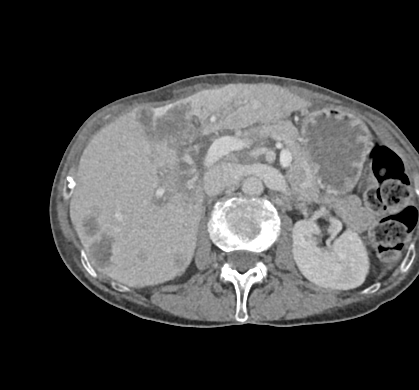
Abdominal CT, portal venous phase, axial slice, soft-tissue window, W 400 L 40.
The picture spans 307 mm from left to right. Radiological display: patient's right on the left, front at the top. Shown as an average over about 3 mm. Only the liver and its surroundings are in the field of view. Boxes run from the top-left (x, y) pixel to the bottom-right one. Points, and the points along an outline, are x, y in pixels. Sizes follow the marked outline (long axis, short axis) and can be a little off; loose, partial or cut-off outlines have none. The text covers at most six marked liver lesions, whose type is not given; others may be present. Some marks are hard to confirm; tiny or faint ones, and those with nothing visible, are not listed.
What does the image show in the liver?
This slice shows four marked liver lesions. (1) 42 x 28 mm poorly enhancing, hypoattenuating mass lesion in the liver, outline 180,105 184,106 187,109 187,113 192,125 192,130 186,138 179,142 154,142 150,141 142,134 141,127 137,120 137,113 139,110 148,108 153,112 155,116 160,116 169,109. (2) Poorly enhancing, hypoattenuating lesion in the right lobe, 40 x 19 mm overall, outline 94,212 99,225 99,229 96,235 99,236 101,234 106,234 114,239 110,261 107,265 102,267 95,264 88,256 88,248 96,237 86,235 82,228 82,222 85,217. (3) Hypoattenuating lesion, 8 mm, in the right hepatic lobe, posteriorly, outline 177,255 179,255 183,260 183,263 181,265 177,265 175,263 175,257. (4) Hypoattenuating focal lesion in the right lobe, toward the back, at (142, 256). It is larger on the slices below.
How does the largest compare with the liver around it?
Lesion 1 measures about 50 HU against about 100 HU in the liver around it.